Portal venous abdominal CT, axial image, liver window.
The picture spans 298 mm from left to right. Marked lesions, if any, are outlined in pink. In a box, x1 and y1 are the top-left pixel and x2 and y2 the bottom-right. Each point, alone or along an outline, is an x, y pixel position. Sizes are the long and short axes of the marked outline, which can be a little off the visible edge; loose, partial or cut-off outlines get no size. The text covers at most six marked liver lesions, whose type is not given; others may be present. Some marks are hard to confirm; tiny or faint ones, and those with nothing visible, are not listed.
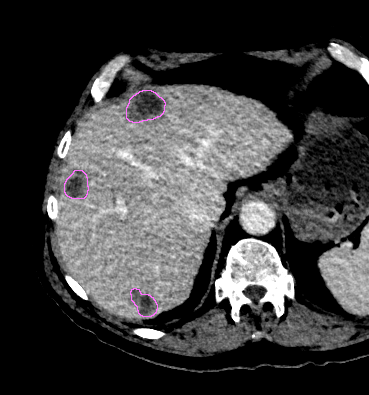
- Findings: This slice shows three marked liver lesions. (1) Ovoid hypoattenuating mass, 32 by 23 mm, in the liver, at (146, 105). (2) Hypoattenuating, poorly enhancing lesion, 23 by 18 mm, in the right lobe, at (76, 186). (3) Ovoid hypoattenuating, poorly enhancing lesion, 26 by 16 mm, in the right hepatic lobe, posteriorly, at (146, 305).
- Appearance: Lesion 1 is hypoattenuating to the liver parenchyma by about 50 HU (30 versus 80 HU).
- Impression: Three liver lesions, the largest 3.2 cm on this slice. All are hypoattenuating to the liver.